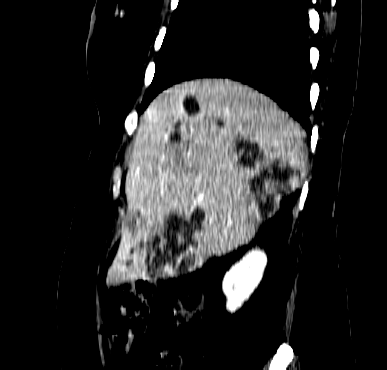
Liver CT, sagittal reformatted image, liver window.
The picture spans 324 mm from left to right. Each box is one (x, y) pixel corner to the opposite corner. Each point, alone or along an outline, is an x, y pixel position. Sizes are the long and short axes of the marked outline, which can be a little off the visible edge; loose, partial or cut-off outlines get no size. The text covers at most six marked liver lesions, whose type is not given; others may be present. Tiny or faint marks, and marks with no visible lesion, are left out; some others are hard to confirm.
On this image: Five focal liver lesions are marked on this plane. (1) Lobulated hypoattenuating lesion, 73 by 67 mm overall, in the right liver lobe, within (123, 206) to (204, 276). (2) Lobulated hypoattenuating lesion, 73 by 48 mm overall, in the right hepatic lobe, abutting the liver capsule, within (234, 137) to (298, 217). (3) Hypoattenuating mass lesion, in the right hepatic lobe, at (177, 158). (4) 18 by 13 mm ovoid hypoattenuating lesion in the right hepatic lobe, within (183, 95) to (198, 115). (5) Hypoattenuating lesion in the right hepatic lobe, at (219, 120). This plane passes near its edge. Lesion 1's attenuation is about 50 HU; the adjacent liver is about 105 HU. It is heterogeneous, ranging from about 15 to 105 HU. It may consist of adjoining lesions.
IMPRESSION: Five liver lesions in the right lobe on this plane. All are hypoattenuating to the liver.